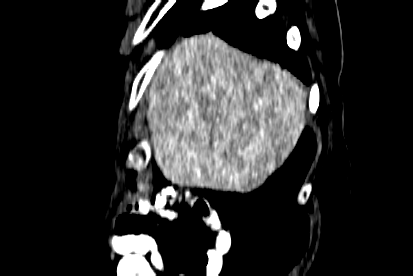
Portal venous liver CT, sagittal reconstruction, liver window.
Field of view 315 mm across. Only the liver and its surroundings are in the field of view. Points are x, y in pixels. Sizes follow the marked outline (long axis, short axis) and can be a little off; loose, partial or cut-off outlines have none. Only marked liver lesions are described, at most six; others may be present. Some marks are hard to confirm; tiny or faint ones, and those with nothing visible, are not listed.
There is a slightly hypoattenuating lesion in the right liver lobe, toward the back. Its attenuation is about 105 HU; the adjacent liver is about 120 HU. It lies at (267, 78).